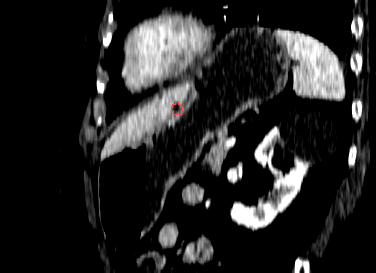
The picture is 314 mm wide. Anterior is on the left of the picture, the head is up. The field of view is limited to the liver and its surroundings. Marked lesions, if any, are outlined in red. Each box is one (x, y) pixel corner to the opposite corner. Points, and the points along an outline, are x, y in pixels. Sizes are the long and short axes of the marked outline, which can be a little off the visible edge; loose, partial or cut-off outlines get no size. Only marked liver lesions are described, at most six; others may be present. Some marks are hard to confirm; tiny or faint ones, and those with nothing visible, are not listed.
CT abdomen, sagittal reconstruction, narrow liver window (level 120, width 200 HU).
FINDINGS: A hypoattenuating lesion is seen in the liver; it measures about 10 by 8 mm on this plane. Its attenuation is about 35 HU; the adjacent liver is about 160 HU.
Conclusion: Hypoattenuating lesion, 1.0 cm, in the liver.